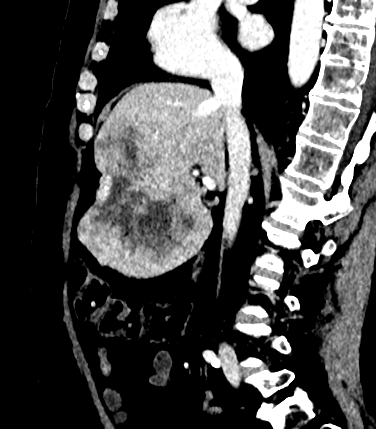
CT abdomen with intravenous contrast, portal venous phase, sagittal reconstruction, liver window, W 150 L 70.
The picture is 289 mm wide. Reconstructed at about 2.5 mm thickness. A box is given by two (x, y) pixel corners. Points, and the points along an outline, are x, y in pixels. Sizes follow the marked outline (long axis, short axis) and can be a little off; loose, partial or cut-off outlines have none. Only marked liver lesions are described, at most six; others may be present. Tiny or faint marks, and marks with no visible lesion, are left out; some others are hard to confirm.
FINDINGS: A large hypoattenuating mass lesion is seen mostly in the left hepatic lobe. It measures about 55 HU against about 100 HU in the liver around it. It enhances only in part, measuring from about 30 to 90 HU. It may consist of adjoining lesions. Position: (143, 224).
Impression: Large hypoattenuating mass lesion mostly in the left hepatic lobe on this plane.